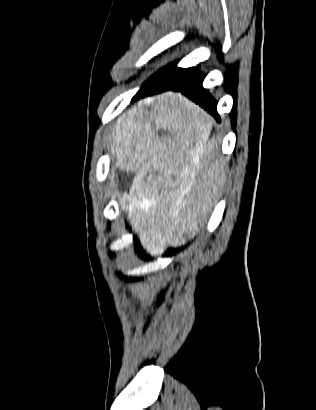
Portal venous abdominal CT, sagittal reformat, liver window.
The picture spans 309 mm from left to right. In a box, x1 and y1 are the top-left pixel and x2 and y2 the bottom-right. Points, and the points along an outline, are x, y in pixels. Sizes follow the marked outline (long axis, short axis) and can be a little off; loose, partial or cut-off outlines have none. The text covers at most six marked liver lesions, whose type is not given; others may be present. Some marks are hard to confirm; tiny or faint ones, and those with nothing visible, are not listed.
FINDINGS: Large nearly isoattenuating mass lesion in the right hepatic lobe, subcapsular. Its outline is notched, as when neighboring lesions touch. It lies at (160, 156).
IMPRESSION: Large nearly isoattenuating mass lesion in the right hepatic lobe.